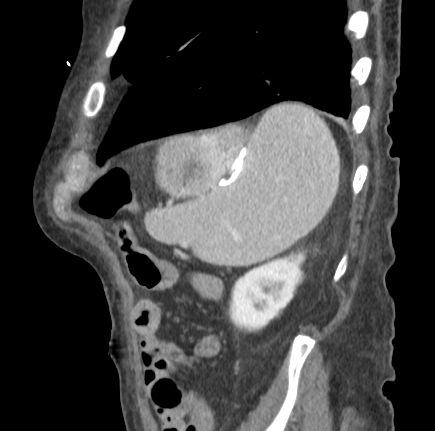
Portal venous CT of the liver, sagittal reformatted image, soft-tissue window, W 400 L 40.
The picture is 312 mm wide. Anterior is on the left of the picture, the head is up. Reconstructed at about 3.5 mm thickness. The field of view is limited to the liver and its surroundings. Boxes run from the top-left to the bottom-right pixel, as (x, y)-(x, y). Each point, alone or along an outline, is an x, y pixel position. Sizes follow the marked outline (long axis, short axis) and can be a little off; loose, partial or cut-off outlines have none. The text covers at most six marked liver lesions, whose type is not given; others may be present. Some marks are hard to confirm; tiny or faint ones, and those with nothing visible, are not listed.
- Findings: Hypoattenuating lesion in the left lobe, subcapsular.
- Appearance: It measures about 100 HU against about 120 HU in the liver around it. It shows heterogeneous contrast enhancement, from about 55 to 125 HU. It could be a cluster of lesions or two adjacent lesions that have merged.
- Position: (185, 172).
- Impression: Hypoattenuating lesion in the left lobe on this plane.